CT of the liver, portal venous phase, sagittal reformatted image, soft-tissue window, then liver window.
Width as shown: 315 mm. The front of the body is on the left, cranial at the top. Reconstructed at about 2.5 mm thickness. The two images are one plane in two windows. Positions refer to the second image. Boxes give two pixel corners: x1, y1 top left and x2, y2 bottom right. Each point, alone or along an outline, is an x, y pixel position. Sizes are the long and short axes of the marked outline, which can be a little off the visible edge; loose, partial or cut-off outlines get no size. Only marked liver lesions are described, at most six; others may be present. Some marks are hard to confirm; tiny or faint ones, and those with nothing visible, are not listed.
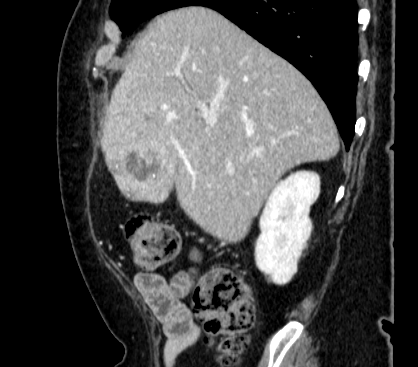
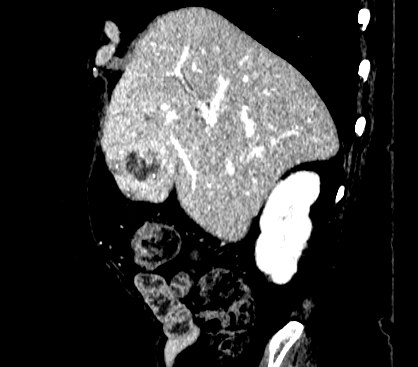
- Findings: A rounded hypoattenuating lesion is seen in the right hepatic lobe, toward the front; it measures about 26 by 24 mm on this plane.
- Appearance: Its attenuation is about 55 HU; the adjacent liver is about 125 HU. It enhances only in part, measuring from about 35 to 115 HU. It is well circumscribed.
- Position: 131,151 137,151 141,154 153,154 158,164 158,170 156,173 152,174 144,181 138,181 137,179 132,178 125,169 126,157.
- Impression: Rounded hypoattenuating lesion in the right hepatic lobe, 2.6 cm on this plane.